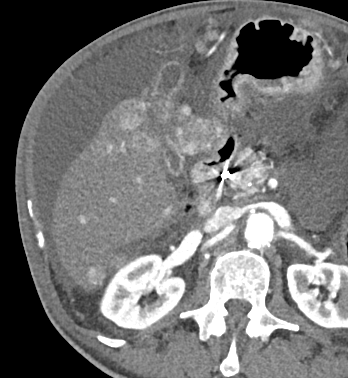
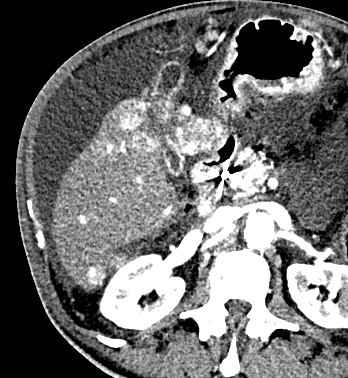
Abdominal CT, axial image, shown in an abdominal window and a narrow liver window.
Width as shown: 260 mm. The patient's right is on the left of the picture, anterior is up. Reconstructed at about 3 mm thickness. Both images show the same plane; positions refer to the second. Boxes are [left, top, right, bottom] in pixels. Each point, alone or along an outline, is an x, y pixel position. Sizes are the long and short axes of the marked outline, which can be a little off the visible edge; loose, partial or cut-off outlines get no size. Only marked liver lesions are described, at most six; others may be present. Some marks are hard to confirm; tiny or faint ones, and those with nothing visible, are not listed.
Four focal liver lesions are marked on this slice. (1) Large hyperattenuating mass lesion, in the liver, at (155, 122). It is larger on the slices above. (2) Hyperattenuating focal lesion, 1.5 x 1.1 cm, in the right hepatic lobe, posteriorly, outline 92,267 100,267 103,270 101,281 97,285 93,285 89,281 89,271. (3) Hyperattenuating focal lesion in the right liver lobe, at (166, 212). (4) Hyperattenuating lesion, in the right liver lobe, at (83, 218). Lesion 1's attenuation is about 70 HU; the adjacent liver is about 45 HU. It is heterogeneous, ranging from about 25 to 120 HU.